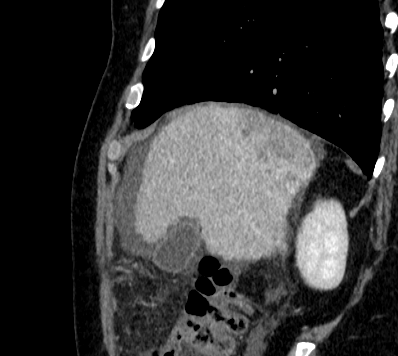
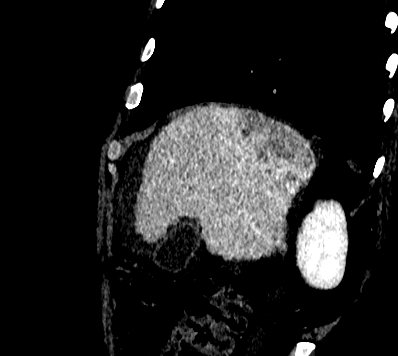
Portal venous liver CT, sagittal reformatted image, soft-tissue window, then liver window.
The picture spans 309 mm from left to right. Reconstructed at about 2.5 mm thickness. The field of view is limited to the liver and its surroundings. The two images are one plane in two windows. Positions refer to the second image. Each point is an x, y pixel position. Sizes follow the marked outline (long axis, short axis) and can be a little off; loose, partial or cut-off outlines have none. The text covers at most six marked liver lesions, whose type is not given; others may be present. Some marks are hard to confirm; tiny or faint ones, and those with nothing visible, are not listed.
FINDINGS: Large hypoattenuating lesion in the right lobe. Its attenuation is about 90 HU; the adjacent liver is about 115 HU. It enhances unevenly, from about 65 to 125 HU. It lies at (271, 142).
Conclusion: Large hypoattenuating lesion in the right lobe.